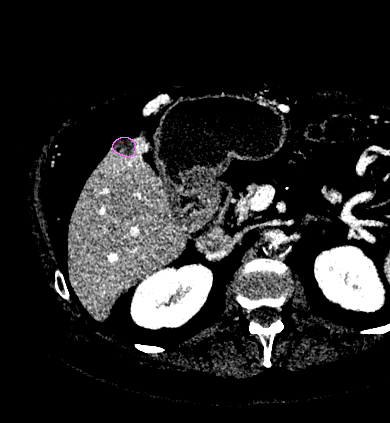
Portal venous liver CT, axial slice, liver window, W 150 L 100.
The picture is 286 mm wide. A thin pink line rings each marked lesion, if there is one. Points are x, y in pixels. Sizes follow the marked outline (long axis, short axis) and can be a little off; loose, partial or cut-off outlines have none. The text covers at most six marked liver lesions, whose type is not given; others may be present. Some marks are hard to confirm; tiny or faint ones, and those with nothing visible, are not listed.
Description: Poorly enhancing, hypoattenuating lesion in the right lobe, anteriorly, about 1.6 x 1.3 cm. It is hypoattenuating to the liver parenchyma by about 65 HU (55 versus 120 HU).
IMPRESSION: Poorly enhancing, hypoattenuating lesion in the right lobe, up to 1.6 cm here.